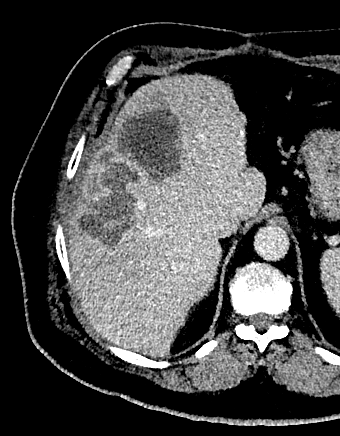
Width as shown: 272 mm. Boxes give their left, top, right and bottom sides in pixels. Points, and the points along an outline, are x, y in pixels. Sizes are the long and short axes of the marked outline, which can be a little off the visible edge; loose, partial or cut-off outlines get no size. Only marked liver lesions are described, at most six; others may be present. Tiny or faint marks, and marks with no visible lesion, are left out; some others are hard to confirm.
Abdominal CT, axial image, liver window.
{"findings": "Hypoattenuating lesion mainly in the right lobe, about 12.4 x 5.5 cm overall.", "appearance": "Its attenuation is about 20 HU; the adjacent liver is about 60 HU. It could be a cluster of lesions or two adjacent lesions that have merged.", "position": "left=78, top=98, right=181, bottom=245.", "impression": "Hypoattenuating lesion mainly in the right lobe, 12.4 cm on this slice."}